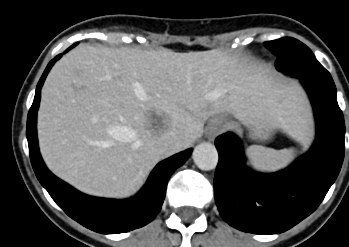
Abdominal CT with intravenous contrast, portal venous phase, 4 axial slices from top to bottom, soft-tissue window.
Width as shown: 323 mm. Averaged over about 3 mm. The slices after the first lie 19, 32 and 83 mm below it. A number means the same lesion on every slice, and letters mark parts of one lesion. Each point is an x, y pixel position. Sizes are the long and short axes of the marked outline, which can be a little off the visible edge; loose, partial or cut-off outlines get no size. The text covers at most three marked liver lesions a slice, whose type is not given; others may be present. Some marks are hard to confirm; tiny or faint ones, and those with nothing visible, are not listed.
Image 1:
This slice shows at least three marked liver lesions. (1) Hypoattenuating lesion, 28 x 26 mm, in the liver, at (156, 122). (2) 9 mm hypoattenuating lesion in the liver, at (208, 107). (3) Hypoattenuating lesion, in the right liver lobe, at (82, 87). Lesion 1 measures about 70 HU against about 110 HU in the liver around it.
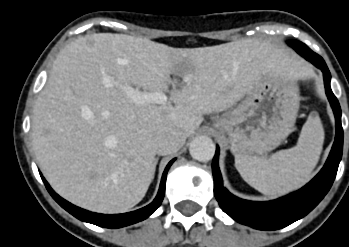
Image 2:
This slice shows at least four marked liver lesions. (4) Rounded hypoattenuating lesion, 23 x 19 mm, in the left liver lobe, at (181, 67). (5) 8 mm hypoattenuating lesion in the right hepatic lobe, at (46, 131). (6) 7 mm hypoattenuating focal lesion in the right lobe, posteriorly, at (92, 176). Lesion 4 measures about 75 HU against about 105 HU in the liver around it.
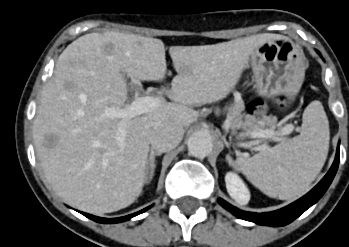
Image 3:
At least four marked liver lesions are seen on this slice. (7) 18 x 16 mm hypoattenuating focal lesion in the right hepatic lobe, at (50, 141). (4) Hypoattenuating lesion, 15 x 12 mm, in the left hepatic lobe, at (185, 69). (8) Round hypoattenuating lesion, 13 x 12 mm, in the liver, at (108, 48). Lesion 7 is hypoattenuating to the liver parenchyma by about 35 HU (75 versus 110 HU).
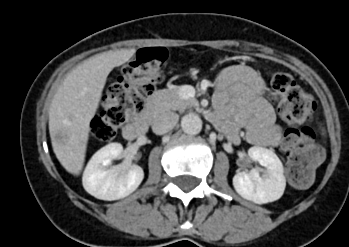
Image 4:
(9) There is a round hypoattenuating focal lesion in the right liver lobe, measuring about 15 x 15 mm. It is hypoattenuating to the liver parenchyma by about 30 HU (80 versus 110 HU).
Summary: More than 15 liver lesions are marked in the scan in both lobes. The largest has a longest axial diameter of 28 mm over all slices, spans 31 mm from top to bottom and holds about 11 mL.